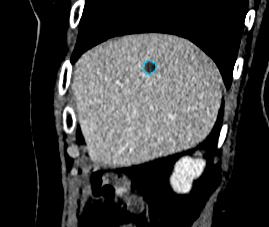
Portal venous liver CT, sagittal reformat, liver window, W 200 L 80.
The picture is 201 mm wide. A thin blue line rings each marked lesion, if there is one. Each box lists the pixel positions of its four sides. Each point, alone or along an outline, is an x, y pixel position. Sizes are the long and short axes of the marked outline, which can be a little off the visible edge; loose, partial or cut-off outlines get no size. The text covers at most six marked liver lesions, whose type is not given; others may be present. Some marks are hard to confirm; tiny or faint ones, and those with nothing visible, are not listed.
A round hypoattenuating lesion is seen in the right liver lobe; it measures about 10 x 8 mm on this plane. It measures about 20 HU against about 100 HU in the liver around it. It is well defined.